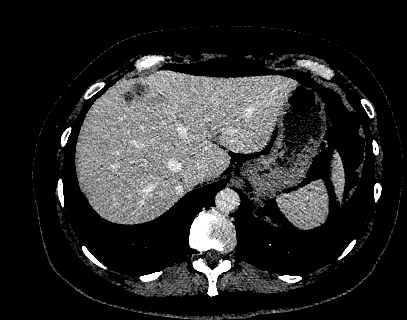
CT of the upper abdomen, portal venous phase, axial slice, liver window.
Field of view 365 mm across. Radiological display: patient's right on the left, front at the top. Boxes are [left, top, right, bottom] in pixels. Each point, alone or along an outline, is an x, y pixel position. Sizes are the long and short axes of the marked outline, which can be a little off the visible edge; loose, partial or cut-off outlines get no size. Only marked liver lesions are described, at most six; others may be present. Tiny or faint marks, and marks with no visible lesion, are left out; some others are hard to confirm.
Hypoattenuating, poorly enhancing focal lesion in the liver, about 23 by 14 mm. It is hypoattenuating to the liver parenchyma by about 45 HU (50 versus 95 HU). Location on the image: [124, 83, 147, 101].